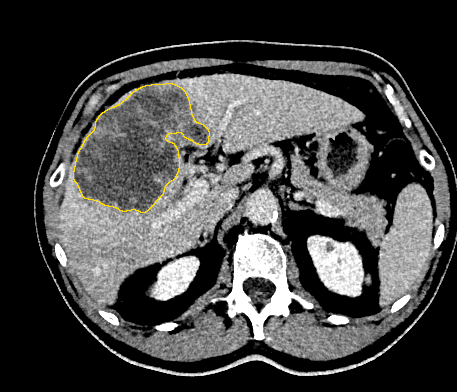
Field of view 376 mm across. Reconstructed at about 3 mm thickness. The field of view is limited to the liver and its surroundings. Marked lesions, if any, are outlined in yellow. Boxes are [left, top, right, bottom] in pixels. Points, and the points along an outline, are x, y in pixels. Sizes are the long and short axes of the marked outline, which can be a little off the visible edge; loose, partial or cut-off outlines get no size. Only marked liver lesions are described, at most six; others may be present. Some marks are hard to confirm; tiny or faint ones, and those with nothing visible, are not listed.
Liver CT, portal venous phase, axial image, liver window.
- Findings: This slice shows a hypoattenuating, poorly enhancing mass mainly in the right lobe, about 11.9 x 7.9 cm.
- Appearance: Its attenuation is about 40 HU; the adjacent liver is about 80 HU.
- Impression: Hypoattenuating, poorly enhancing mass mainly in the right lobe, 11.9 cm on this slice.